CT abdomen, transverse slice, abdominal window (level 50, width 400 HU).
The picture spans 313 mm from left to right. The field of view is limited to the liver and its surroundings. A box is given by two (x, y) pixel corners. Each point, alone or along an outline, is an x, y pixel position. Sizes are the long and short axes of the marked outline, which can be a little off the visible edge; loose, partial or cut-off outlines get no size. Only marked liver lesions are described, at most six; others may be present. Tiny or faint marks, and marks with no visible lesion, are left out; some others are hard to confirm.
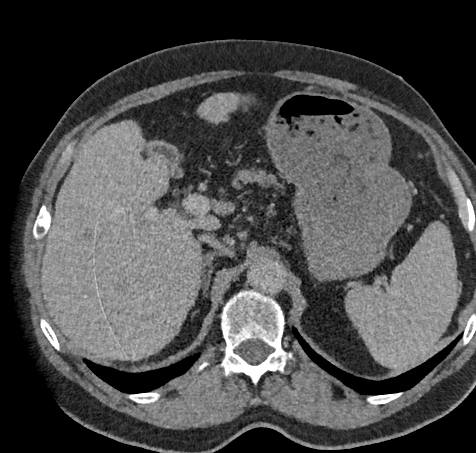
{"findings": "A hypoattenuating lesion is seen in the right hepatic lobe; it measures about 6 mm on this slice. At this size it is too small to characterize.", "position": "(83, 231)-(91, 238).", "impression": "Hypoattenuating lesion in the right hepatic lobe, 6 mm on this slice."}